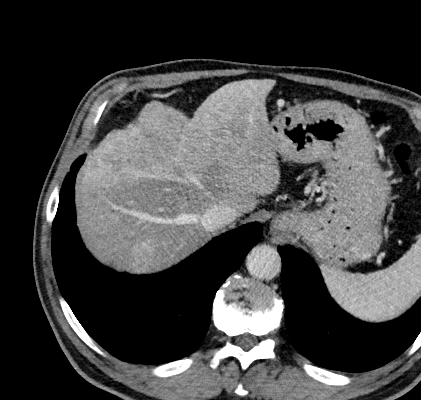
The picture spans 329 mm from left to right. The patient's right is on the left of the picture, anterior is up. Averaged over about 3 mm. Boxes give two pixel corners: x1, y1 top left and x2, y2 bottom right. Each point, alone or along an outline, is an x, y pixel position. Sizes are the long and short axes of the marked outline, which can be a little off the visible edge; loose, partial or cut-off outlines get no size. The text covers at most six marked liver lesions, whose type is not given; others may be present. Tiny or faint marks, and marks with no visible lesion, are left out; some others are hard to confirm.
CT abdomen, axial slice, soft-tissue window, W 360 L 60.
On this image: This slice shows at least three marked areas, which belong to at least two liver lesions. (1a) Large part, in the liver, at (158, 139). (1b) Lobulated part, in the left liver lobe, at (237, 126). (2) 22 x 19 mm round hyperattenuating focal lesion in the right liver lobe, posteriorly, outline 137,245 148,245 153,251 155,257 153,262 147,268 140,271 136,270 132,263 133,249.
IMPRESSION: Multiple liver lesions in both lobes.